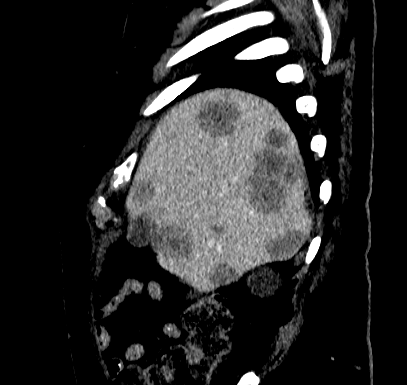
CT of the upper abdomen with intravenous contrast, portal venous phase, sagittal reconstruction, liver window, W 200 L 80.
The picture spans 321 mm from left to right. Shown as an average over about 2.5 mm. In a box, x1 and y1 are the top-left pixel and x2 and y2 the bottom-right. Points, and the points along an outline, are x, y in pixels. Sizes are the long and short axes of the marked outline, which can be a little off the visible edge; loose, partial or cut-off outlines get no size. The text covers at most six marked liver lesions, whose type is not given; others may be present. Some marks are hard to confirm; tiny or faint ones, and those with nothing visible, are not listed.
Seven marked liver lesions are seen on this plane. (1) Poorly enhancing, hypoattenuating mass, 68 x 42 mm, in the right liver lobe, outline 273,128 286,134 287,145 283,151 288,155 290,153 296,153 301,162 304,176 302,179 289,186 287,197 279,211 267,214 257,211 251,203 247,180 254,168 254,156 266,145 266,134. (2) 42 x 30 mm hypoattenuating mass lesion in the right liver lobe, outline 149,224 154,224 155,226 160,227 176,226 184,229 189,234 192,242 192,249 188,258 183,261 182,265 176,264 173,260 161,260 157,251 147,236 147,228. (3) Poorly enhancing, hypoattenuating mass, 38 x 32 mm, in the right liver lobe, outline 226,91 229,93 230,100 237,106 240,113 239,117 236,120 234,124 234,130 230,135 212,136 209,132 202,130 197,122 196,115 200,111 203,104 209,100 221,98. (4) Hypoattenuating, poorly enhancing mass lesion, 31 x 20 mm, in the right lobe, toward the back, subcapsular, outline 287,231 295,231 301,234 301,241 299,245 293,254 288,258 281,260 272,259 266,249 267,243 273,238. (5) 23 x 17 mm poorly enhancing, hypoattenuating lesion in the right liver lobe, subcapsular, outline 219,264 227,264 235,270 237,275 232,282 227,284 213,284 210,282 209,276 215,267. (6) Hypoattenuating lesion, in the right hepatic lobe, anteriorly, at (143, 189). This plane passes near its edge. Lesion 1 is hypoattenuating to the liver parenchyma by about 40 HU (60 versus 100 HU).